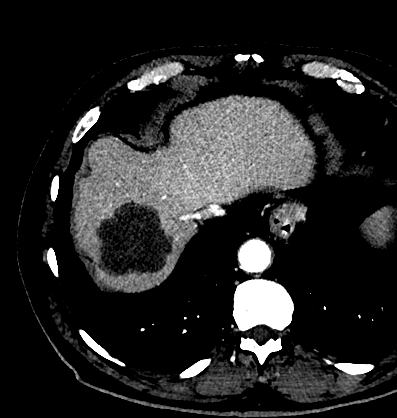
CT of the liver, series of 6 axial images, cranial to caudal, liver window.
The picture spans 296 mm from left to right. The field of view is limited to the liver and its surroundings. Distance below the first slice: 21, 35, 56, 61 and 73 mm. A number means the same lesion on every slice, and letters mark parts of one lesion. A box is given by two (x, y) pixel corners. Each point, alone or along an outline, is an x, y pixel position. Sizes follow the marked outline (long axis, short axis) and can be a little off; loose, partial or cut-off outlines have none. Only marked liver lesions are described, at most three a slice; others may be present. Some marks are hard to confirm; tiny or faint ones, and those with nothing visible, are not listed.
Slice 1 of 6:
(1) A hypoattenuating lesion is seen in the right liver lobe; it measures about 60 x 56 mm on this slice. Its attenuation is about 25 HU; the adjacent liver is about 90 HU. It is well defined. It lies within (97, 202)-(171, 275).
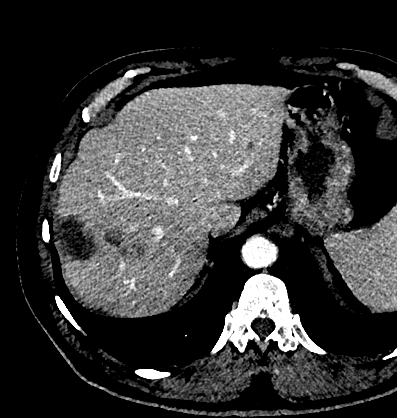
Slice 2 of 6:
There are four marked areas on this slice; they are parts of three liver lesions. (2) Ovoid hypoattenuating mass in the right lobe, subcapsular, at (77, 244). This slice passes near its upper end. (1a) Hypoattenuating part in the right liver lobe, at (113, 237). It is larger on the slices above. (1b) Hypoattenuating part, in the right liver lobe, at (140, 251). It is larger on the slices above. Lesion 2 is hypoattenuating to the liver parenchyma by about 60 HU (35 versus 95 HU).
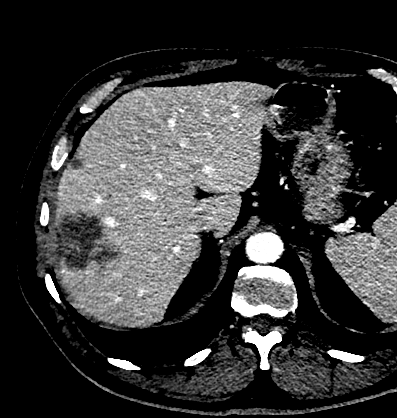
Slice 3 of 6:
Two focal liver lesions are marked on this slice. (2) 50 x 43 mm hypoattenuating mass in the right lobe, within (54, 213)-(116, 269). (3) 9 mm hypoattenuating lesion in the right hepatic lobe, within (71, 158)-(82, 167). Lesion 3 is too small to characterize. Lesion 2 is hypoattenuating to the liver parenchyma by about 50 HU (50 versus 100 HU).
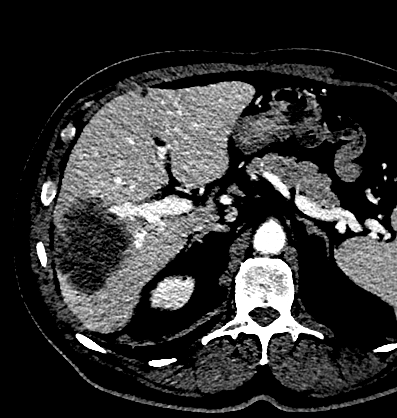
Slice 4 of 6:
Two focal liver lesions are marked on this slice. (2) 73 x 62 mm hypoattenuating mass in the right lobe, within (51, 197)-(133, 294). (4) 6 mm hypoattenuating focal lesion in the liver, within (141, 89)-(147, 95). Lesion 4 is too small to characterize. Lesion 2's attenuation is about 35 HU; the adjacent liver is about 100 HU.
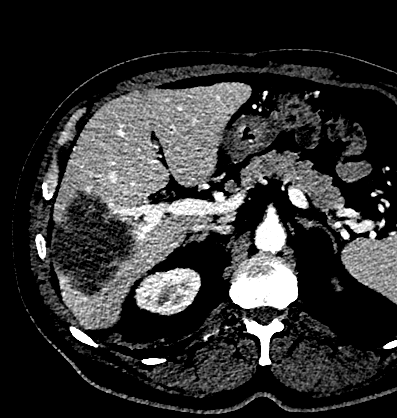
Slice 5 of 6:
(2) Hypoattenuating mass in the right lobe, about 78 x 64 mm. It measures about 35 HU against about 100 HU in the liver around it. Its bounding box is (50, 191)-(134, 294).
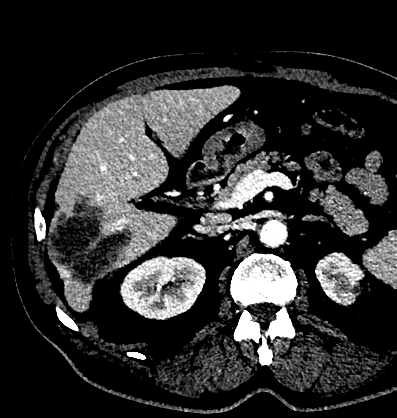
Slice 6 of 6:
(2) A hypoattenuating lesion is seen in the right hepatic lobe; it measures about 65 x 62 mm on this slice. It is hypoattenuating to the liver parenchyma by about 70 HU (35 versus 105 HU). Its attenuation is heterogeneous, from about 15 to 75 HU. Position: (49, 197)-(131, 283).
Conclusion: The scan holds five marked liver lesions in both lobes. The largest spans 66 mm transverse, 78 mm anteroposterior and 85 mm craniocaudal, volume about 140 mL.